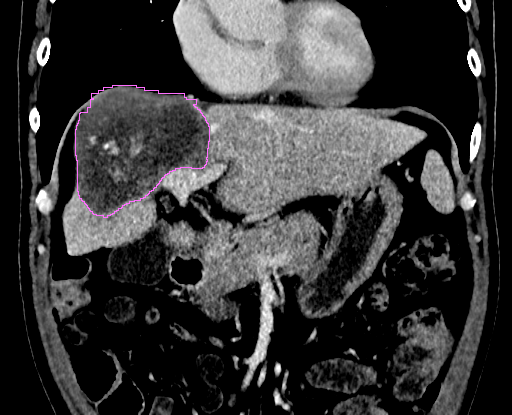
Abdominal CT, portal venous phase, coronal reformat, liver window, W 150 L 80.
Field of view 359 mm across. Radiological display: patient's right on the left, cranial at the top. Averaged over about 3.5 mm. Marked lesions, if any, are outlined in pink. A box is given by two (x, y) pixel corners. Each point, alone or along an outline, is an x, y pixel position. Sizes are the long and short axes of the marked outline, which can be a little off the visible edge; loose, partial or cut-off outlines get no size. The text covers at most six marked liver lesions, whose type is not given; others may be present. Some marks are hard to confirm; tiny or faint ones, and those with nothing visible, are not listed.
- Findings: Hypoattenuating, poorly enhancing lesion mostly in the right hepatic lobe, about 106 x 84 mm.
- Appearance: Its attenuation is about 45 HU; the adjacent liver is about 95 HU.
- Impression: Hypoattenuating, poorly enhancing lesion mostly in the right hepatic lobe, 10.6 cm on this plane.